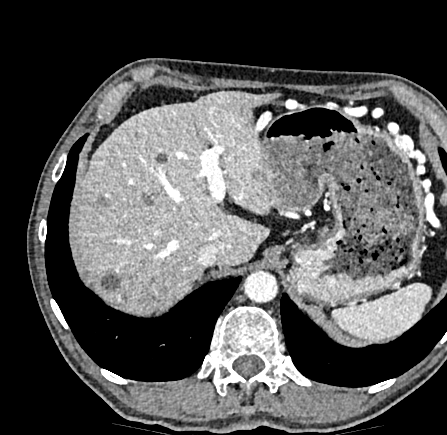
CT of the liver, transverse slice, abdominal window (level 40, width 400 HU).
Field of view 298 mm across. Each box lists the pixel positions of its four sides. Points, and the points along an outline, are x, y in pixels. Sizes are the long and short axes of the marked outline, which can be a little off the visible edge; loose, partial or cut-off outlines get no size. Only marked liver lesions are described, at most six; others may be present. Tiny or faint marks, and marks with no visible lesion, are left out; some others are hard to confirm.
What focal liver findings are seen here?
At least four marked liver lesions are seen on this slice. (1) 1.4 x 1.3 cm round hypoattenuating lesion in the right liver lobe, toward the back, within left=100, top=272, right=120, bottom=291. (2) Hypoattenuating focal lesion in the liver, at (147, 200). This slice passes near its upper end. (3) Hypoattenuating lesion, 0.7 cm, in the right hepatic lobe, within left=96, top=197, right=106, bottom=205. (4) 0.7 cm hypoattenuating lesion in the liver, within left=156, top=154, right=166, bottom=162. Lesion 4 is too small to characterize.
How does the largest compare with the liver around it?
Lesion 1 measures about 10 HU against about 120 HU in the liver around it. Its margin is well defined.